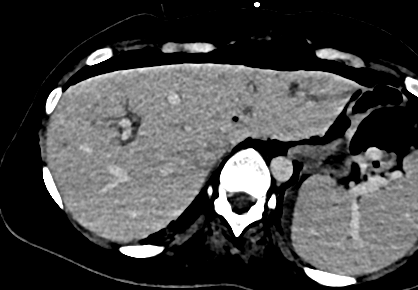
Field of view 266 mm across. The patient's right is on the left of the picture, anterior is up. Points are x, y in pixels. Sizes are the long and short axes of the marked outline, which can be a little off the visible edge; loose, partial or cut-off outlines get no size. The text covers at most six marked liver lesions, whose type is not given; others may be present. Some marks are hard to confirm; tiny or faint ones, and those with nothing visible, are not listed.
Portal venous CT of the liver, axial image, liver window.
FINDINGS: There is a hypoattenuating focal lesion in the liver, measuring about 7 mm. At this size it is too small to characterize. It lies at (294, 87).
Impression: Hypoattenuating focal lesion in the liver, up to 7 mm here.